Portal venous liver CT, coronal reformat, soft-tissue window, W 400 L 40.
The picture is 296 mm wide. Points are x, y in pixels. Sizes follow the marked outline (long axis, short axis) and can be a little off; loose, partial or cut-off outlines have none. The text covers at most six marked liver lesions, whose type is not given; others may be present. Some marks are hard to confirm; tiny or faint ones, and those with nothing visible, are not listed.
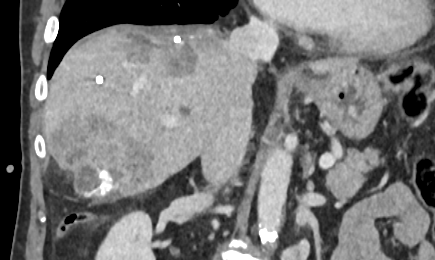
On this image: Two marked liver lesions are seen on this plane. (1) Hypoattenuating lesion, 77 by 56 mm, in the right liver lobe, subcapsular, at (99, 150). (2) Large hypoattenuating lesion, in the liver, subcapsular, at (173, 48). Lesion 1 is hypoattenuating to the liver parenchyma by about 30 HU (80 versus 110 HU). Its attenuation is heterogeneous, from about 40 to 115 HU. It contains markedly hyperattenuating material (over 300 HU).
Summary: Multiple liver lesions.